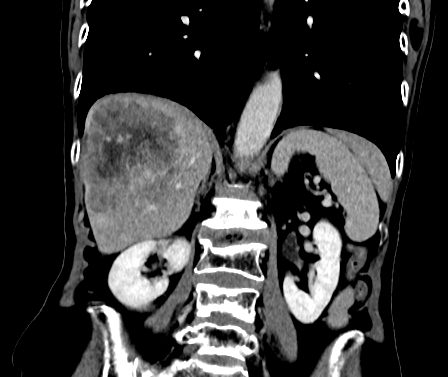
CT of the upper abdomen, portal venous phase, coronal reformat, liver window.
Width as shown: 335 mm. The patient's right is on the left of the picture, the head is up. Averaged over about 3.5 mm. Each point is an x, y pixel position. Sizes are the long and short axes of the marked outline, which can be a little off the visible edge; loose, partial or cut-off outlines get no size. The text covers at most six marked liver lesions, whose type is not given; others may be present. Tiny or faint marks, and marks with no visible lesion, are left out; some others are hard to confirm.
{"findings": "There is a hypoattenuating mass in the right liver lobe, measuring about 9.1 x 7.6 cm.", "appearance": "It is hypoattenuating to the liver parenchyma by about 25 HU (60 versus 85 HU).", "impression": "Hypoattenuating mass, 9.1 cm, in the right liver lobe."}